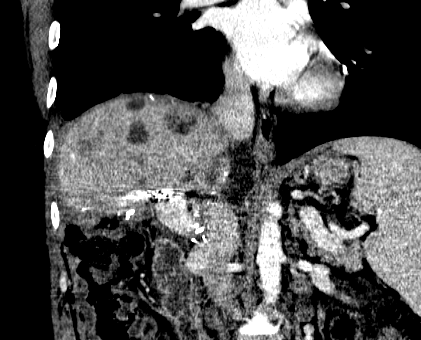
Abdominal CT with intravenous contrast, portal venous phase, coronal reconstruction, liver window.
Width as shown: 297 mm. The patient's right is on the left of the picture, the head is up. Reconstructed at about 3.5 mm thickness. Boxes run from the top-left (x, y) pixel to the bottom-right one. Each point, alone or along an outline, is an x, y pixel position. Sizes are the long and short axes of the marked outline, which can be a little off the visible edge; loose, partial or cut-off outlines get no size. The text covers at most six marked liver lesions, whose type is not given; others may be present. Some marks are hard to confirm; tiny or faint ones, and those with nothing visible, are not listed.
Description: This plane shows four marked liver lesions. (1) Round poorly enhancing, hypoattenuating lesion in the liver, at (138, 134). Only its margin lies in this plane. (2) Oval hypoattenuating, poorly enhancing lesion, 20 x 13 mm, in the liver, within (167, 113) to (194, 134). (3) Ovoid hypoattenuating lesion, 12 x 9 mm, in the liver, within (127, 98) to (143, 110). (4) Hypoattenuating focal lesion in the liver, at (188, 177). This plane passes near its edge. Lesion 1 is hypoattenuating to the liver parenchyma by about 50 HU (40 versus 90 HU).
Conclusion: Multiple liver lesions, up to 2.0 cm here. All are hypoattenuating to the liver.